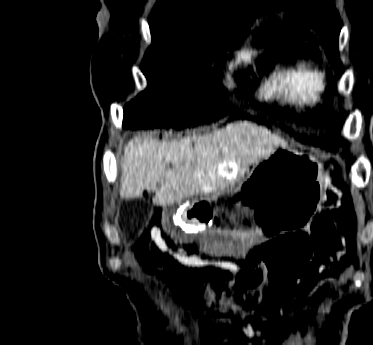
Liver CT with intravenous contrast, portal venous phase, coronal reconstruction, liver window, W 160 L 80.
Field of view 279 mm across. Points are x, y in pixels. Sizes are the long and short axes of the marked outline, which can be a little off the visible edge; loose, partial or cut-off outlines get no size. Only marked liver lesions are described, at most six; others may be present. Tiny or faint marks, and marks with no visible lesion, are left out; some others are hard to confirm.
{"findings": "A hyperattenuating lesion is seen in the left lobe.", "position": "It lies at (228, 170).", "impression": "Hyperattenuating lesion in the left lobe."}